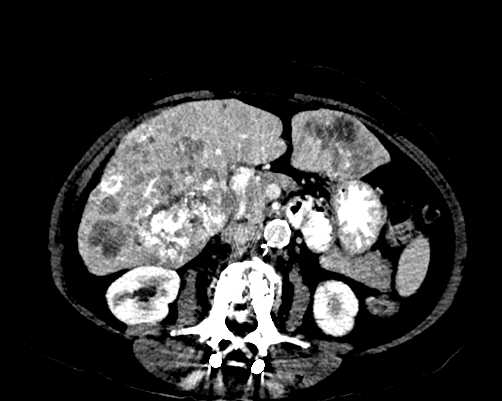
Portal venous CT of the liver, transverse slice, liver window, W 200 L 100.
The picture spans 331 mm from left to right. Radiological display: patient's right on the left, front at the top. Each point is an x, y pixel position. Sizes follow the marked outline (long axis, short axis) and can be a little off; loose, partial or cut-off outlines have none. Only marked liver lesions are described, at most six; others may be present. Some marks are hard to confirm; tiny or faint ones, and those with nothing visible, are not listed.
On this image: This slice shows three marked areas, which belong to two liver lesions. (1a) Large heterogeneously enhancing part mostly in the right hepatic lobe, at (172, 216). (2) 5.2 x 3.1 cm hypoattenuating mass lesion in the left lobe, at (352, 151). (1b) 2.7 x 1.4 cm nearly isoattenuating part in the right liver lobe, at (109, 203). Part 1a could be a cluster of lesions or two adjacent lesions that have merged.
IMPRESSION: Multiple liver lesions in both lobes.